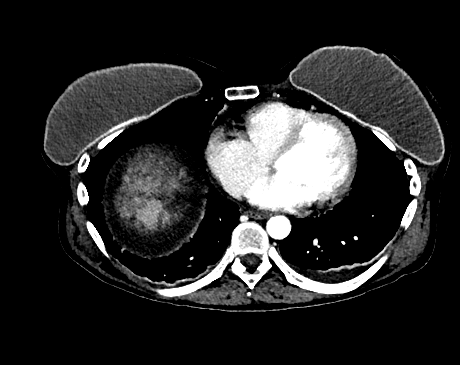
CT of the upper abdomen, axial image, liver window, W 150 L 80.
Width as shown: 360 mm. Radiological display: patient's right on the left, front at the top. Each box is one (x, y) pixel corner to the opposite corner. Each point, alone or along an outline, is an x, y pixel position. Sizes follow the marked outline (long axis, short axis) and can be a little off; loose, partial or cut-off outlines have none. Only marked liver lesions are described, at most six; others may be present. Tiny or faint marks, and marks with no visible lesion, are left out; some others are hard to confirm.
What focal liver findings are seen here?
Lesion in the right hepatic lobe. This slice passes near its upper end.
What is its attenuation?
Its attenuation is heterogeneous, from about 5 to 65 HU.
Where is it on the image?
It lies at (176, 197).